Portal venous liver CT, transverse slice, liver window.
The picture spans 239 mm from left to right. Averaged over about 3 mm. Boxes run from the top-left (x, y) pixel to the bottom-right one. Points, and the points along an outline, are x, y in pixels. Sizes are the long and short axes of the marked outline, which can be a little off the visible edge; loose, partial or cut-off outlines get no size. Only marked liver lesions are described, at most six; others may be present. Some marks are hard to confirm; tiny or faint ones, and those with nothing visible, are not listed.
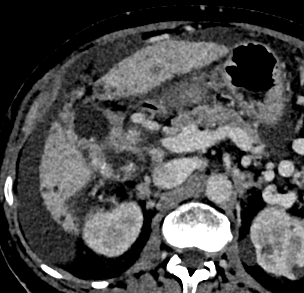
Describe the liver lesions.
Three marked liver lesions are seen on this slice. (1) Hypoattenuating lesion, in the left liver lobe, at (154, 69). It is larger on the slices below. (2) Hypoattenuating lesion, 5 mm, in the right liver lobe, posteriorly, outline 61,216 64,216 64,219 62,221 60,220. (3) 4 mm hypoattenuating lesion in the right lobe, outline 54,187 57,187 57,190 54,190. At this size, lesions 2 and 3 are too small to characterize.